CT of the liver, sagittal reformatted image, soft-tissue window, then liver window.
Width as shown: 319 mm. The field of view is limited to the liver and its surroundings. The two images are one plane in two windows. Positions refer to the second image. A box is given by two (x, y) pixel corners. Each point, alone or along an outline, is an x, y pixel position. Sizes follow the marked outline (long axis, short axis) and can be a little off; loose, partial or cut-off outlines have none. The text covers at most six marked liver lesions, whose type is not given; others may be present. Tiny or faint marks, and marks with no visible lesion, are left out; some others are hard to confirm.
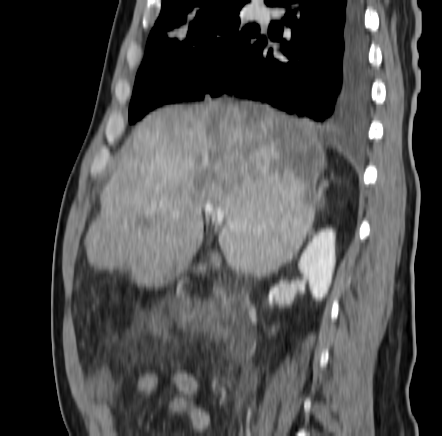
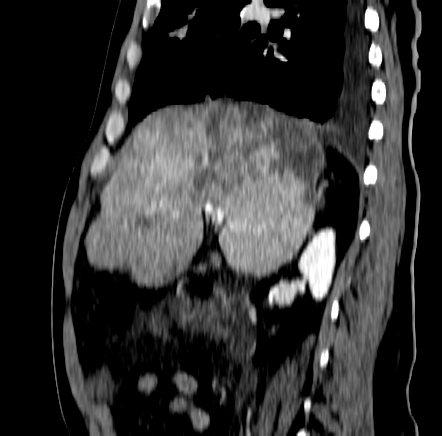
This plane shows at least three marked liver lesions. (1) Large hypoattenuating mass lesion in the liver, at (237, 134). (2) Hypoattenuating lesion, in the liver, at (175, 267). Only its margin lies in this plane. (3) Hypoattenuating focal lesion in the liver, at (144, 222). Lesion 1 is hypoattenuating to the liver parenchyma by about 30 HU (50 versus 80 HU). It is heterogeneous, ranging from about 25 to 80 HU. It could be a cluster of lesions or two adjacent lesions that have merged.